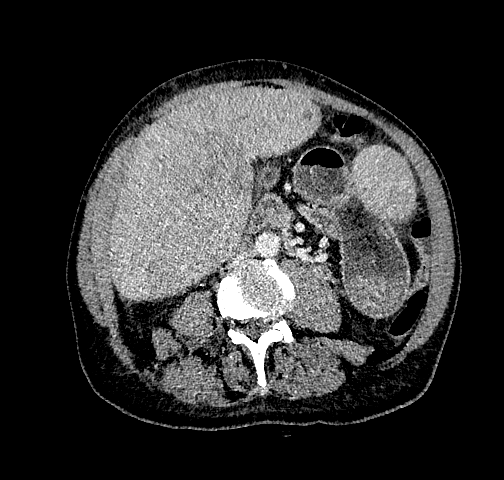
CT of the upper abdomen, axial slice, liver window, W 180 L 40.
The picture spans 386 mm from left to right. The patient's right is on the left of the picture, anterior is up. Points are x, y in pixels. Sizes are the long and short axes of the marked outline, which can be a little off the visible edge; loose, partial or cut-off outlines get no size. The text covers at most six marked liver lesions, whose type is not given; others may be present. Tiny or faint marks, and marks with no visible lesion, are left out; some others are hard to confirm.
- Findings: Two marked liver lesions are seen on this slice. (1) Faintly hypoattenuating lesion in the liver, at (211, 179). This slice passes near its lower end. (2) 5 mm hypoattenuating lesion in the left liver lobe, at (308, 115). At this size, lesion 2 is too small to characterize.
- Appearance: Lesion 1's attenuation is about 50 HU; the adjacent liver is about 60 HU. It could be a cluster of lesions or two adjacent lesions that have merged.
- Impression: Two liver lesions on this slice.